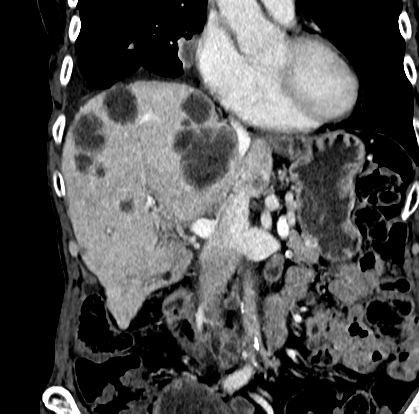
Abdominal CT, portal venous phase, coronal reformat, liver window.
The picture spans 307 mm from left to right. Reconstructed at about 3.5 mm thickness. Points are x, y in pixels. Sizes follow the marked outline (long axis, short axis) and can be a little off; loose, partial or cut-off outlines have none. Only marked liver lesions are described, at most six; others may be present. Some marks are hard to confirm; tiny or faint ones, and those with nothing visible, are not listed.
Description: This plane shows six marked areas, which belong to five liver lesions. (1) Poorly enhancing, hypoattenuating lesion, 7.3 x 4.7 cm, in the liver, at (206, 149). (2a) Poorly enhancing, hypoattenuating part, 4.9 x 2.7 cm, in the right liver lobe, at (88, 135). (2b) Hypoattenuating part, 3.1 x 2.5 cm, in the right lobe, abutting the liver capsule, at (119, 104). (3) Rounded hypoattenuating, poorly enhancing focal lesion, 1.1 x 1.0 cm, in the right lobe, at (127, 205). (4) Hypoattenuating lesion in the liver, at (258, 183). Only its margin lies in this plane. (5) Hypoattenuating lesion, in the right lobe, at (167, 275). Lesion 1 is hypoattenuating to the liver parenchyma by about 60 HU (45 versus 105 HU).
IMPRESSION: Multiple liver lesions, up to 7.3 cm here. All are hypoattenuating to the liver.